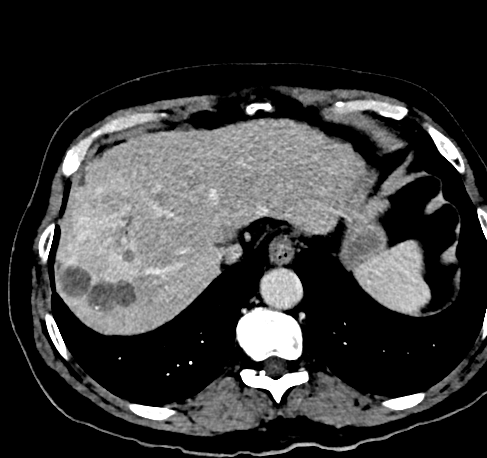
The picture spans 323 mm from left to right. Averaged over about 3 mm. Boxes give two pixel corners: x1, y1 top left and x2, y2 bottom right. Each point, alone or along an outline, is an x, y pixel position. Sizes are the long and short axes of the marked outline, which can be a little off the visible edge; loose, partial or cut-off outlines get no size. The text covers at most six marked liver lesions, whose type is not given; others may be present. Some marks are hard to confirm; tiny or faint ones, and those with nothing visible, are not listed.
Portal venous CT of the liver, transverse slice, liver window.
This slice shows three marked liver lesions. (1) Lobulated hypoattenuating, poorly enhancing lesion, 5.3 x 2.0 cm overall, in the right liver lobe, posteriorly, within x1=59 y1=267 x2=135 y2=311. (2) Mildly hypoattenuating lesion, in the right hepatic lobe, at (113, 201). It is larger on the slices below. (3) Hypoattenuating lesion, 0.7 cm, in the right lobe, within x1=123 y1=251 x2=133 y2=260. At this size, lesion 3 is too small to characterize. Lesion 1's attenuation is about 45 HU; the adjacent liver is about 100 HU. It may consist of adjoining lesions.